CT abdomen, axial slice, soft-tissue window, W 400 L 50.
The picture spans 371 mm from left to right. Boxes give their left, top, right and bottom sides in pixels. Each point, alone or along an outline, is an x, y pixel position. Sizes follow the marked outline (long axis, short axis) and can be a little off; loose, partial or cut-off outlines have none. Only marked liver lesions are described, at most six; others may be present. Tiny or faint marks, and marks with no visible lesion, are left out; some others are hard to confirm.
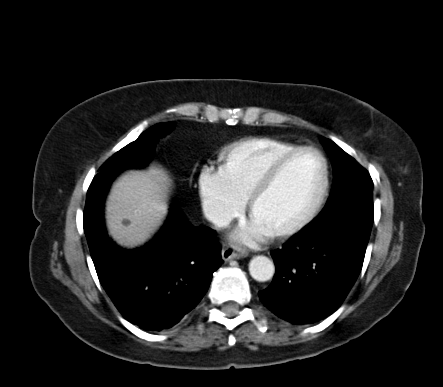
Findings: This slice shows a hypoattenuating lesion in the right liver lobe, about 0.7 cm. It is too small to characterize. Position: left=122, top=219, right=130, bottom=225.
IMPRESSION: Hypoattenuating lesion in the right liver lobe, up to 7 mm here.